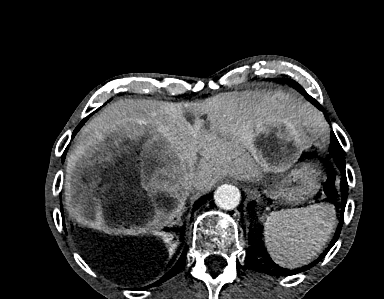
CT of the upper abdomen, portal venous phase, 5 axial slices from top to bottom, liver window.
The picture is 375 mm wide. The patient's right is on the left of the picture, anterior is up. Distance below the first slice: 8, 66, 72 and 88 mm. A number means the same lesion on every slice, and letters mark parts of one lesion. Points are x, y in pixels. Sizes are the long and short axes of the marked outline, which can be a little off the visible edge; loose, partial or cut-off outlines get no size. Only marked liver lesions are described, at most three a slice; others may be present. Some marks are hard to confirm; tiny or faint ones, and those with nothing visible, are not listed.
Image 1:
This slice shows at least three marked liver lesions. (1) 11.6 x 10.6 cm round hypoattenuating mass lesion mainly in the right lobe, at (131, 180). (2) 4.6 x 3.7 cm poorly enhancing, hypoattenuating lesion in the left liver lobe, at (274, 143). (3) Hypoattenuating lesion, in the left hepatic lobe, at (194, 116). Lesion 1 is hypoattenuating to the liver parenchyma by about 40 HU (55 versus 95 HU). It enhances only in part, measuring from about 20 to 90 HU.
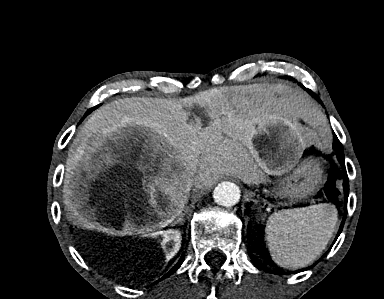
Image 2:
Three marked liver lesions are seen on this slice. (1) Hypoattenuating mass, 11.6 x 10.5 cm, mostly in the right hepatic lobe, at (132, 180). (2) 4.9 x 4.8 cm poorly enhancing, hypoattenuating mass lesion in the left liver lobe, at (277, 145). (3) Hypoattenuating lesion, in the left lobe, at (197, 115). Lesion 1's attenuation is about 55 HU; the adjacent liver is about 100 HU. It is partially enhancing, ranging from about 20 to 90 HU.
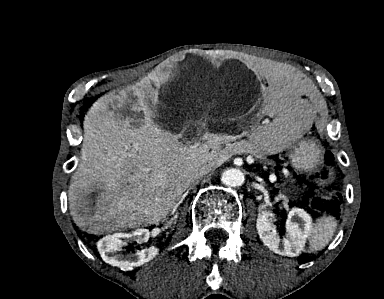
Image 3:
This slice shows three marked liver lesions. (4) Hypoattenuating, poorly enhancing lesion, 11.0 x 8.8 cm, mostly in the left hepatic lobe, at (206, 93). (5) Mildly hypoattenuating lesion, in the right liver lobe, at (87, 201). (6) Hypoattenuating mass lesion in the liver, at (127, 108). Lesion 4's attenuation is about 35 HU; the adjacent liver is about 95 HU.
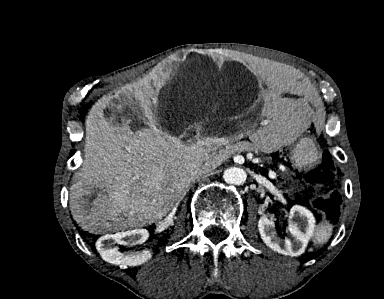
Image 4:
Three marked liver lesions are seen on this slice. (4) 11.2 x 9.6 cm rounded poorly enhancing, hypoattenuating mass mostly in the left hepatic lobe, at (199, 95). (6) Hypoattenuating lesion, 4.7 x 3.8 cm, mostly in the right hepatic lobe, at (125, 111). (5) 3.4 x 2.6 cm ovoid faintly hypoattenuating lesion in the right hepatic lobe, at (92, 199). Lesion 4 is hypoattenuating to the liver parenchyma by about 60 HU (35 versus 95 HU).
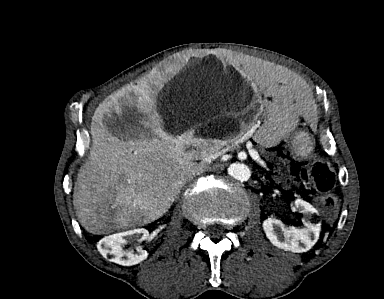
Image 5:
Four focal liver lesions are marked on this slice. (4) Large hypoattenuating lesion, mostly in the left hepatic lobe, at (204, 93). (6) 5.4 x 4.8 cm hypoattenuating lesion mostly in the right hepatic lobe, at (124, 120). (5) Slightly hypoattenuating lesion, in the right hepatic lobe, at (107, 214). Lesion 4 measures about 35 HU against about 95 HU in the liver around it. It enhances only in part, measuring from about 25 to 90 HU.
IMPRESSION: These slices show seven marked liver lesions in both lobes. The largest is 11.4 x 11.8 x 10.8 cm in extent (transverse x anteroposterior x craniocaudal), about 680 mL.